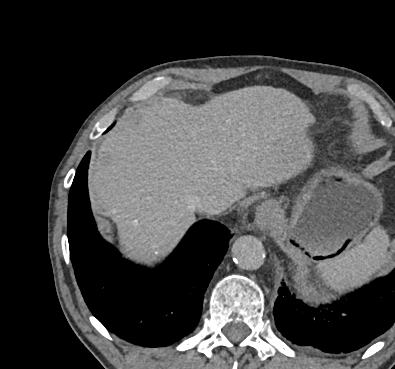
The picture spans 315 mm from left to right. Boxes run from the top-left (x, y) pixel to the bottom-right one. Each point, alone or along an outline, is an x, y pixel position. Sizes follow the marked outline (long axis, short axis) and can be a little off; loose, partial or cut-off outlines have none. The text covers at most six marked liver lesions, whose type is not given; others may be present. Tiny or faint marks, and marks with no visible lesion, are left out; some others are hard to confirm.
CT abdomen, axial image, soft-tissue window.
This slice shows a round hypoattenuating lesion in the liver, about 1.4 x 1.3 cm. It is hypoattenuating to the liver parenchyma by about 20 HU (55 versus 75 HU). Outline: 132,111 136,111 141,115 141,121 139,125 135,127 131,127 126,121 127,115.